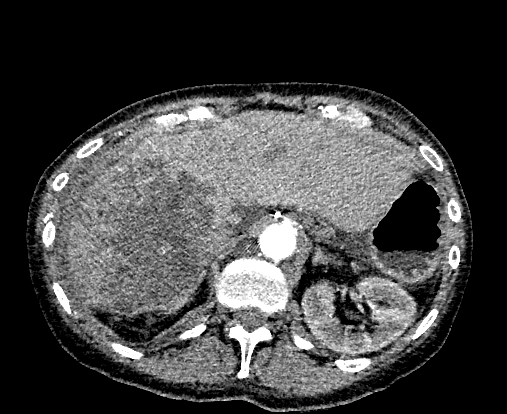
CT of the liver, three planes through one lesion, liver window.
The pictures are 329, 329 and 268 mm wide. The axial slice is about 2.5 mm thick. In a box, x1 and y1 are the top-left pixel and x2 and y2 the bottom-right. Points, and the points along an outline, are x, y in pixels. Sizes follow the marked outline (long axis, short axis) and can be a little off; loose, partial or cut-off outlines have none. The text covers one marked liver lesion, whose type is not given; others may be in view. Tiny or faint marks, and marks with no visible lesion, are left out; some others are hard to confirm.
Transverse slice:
A large lesion is seen mainly in the right lobe. Position: (158, 215).
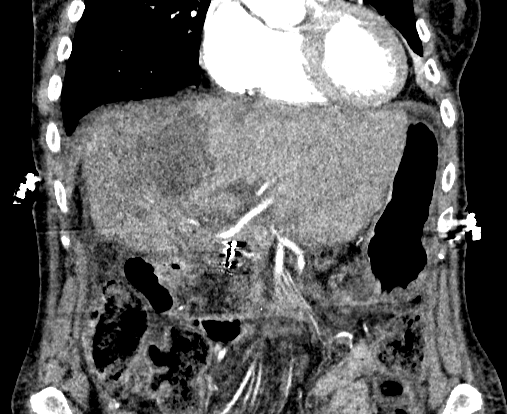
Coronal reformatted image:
Location on the image: (165, 164).
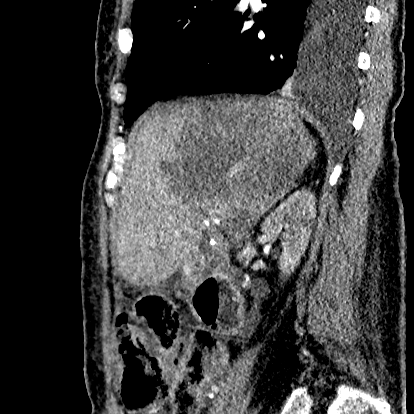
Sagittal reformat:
Location on the image: (243, 166).
Impression: Large lesion mainly in the right lobe.